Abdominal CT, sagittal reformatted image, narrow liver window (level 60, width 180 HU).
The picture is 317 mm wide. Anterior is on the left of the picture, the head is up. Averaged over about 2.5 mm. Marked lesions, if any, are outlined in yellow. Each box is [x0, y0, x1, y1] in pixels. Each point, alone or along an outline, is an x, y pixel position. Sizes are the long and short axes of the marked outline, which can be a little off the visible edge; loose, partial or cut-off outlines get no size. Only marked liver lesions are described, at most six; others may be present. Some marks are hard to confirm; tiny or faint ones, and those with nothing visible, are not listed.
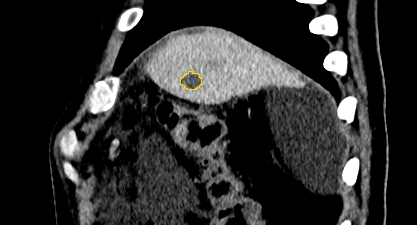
Description: This plane shows a hypoattenuating lesion in the right liver lobe, about 15 by 13 mm. It is hypoattenuating to the liver parenchyma by about 55 HU (35 versus 90 HU). Its margin is well defined.
Summary: Hypoattenuating lesion in the right liver lobe, up to 1.5 cm here.